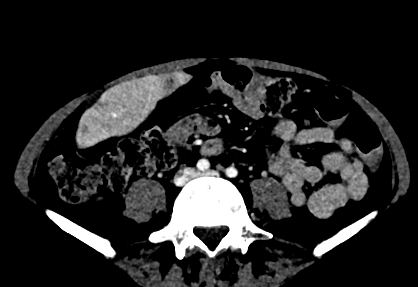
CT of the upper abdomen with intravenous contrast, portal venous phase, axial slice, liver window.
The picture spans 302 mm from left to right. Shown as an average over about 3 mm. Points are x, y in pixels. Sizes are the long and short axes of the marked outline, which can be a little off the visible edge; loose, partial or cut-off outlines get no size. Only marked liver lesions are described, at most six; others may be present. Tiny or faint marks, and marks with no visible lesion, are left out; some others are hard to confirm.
There is a hypoattenuating lesion in the liver. This slice passes near its lower end. It measures about 65 HU against about 105 HU in the liver around it. Position: (169, 82).